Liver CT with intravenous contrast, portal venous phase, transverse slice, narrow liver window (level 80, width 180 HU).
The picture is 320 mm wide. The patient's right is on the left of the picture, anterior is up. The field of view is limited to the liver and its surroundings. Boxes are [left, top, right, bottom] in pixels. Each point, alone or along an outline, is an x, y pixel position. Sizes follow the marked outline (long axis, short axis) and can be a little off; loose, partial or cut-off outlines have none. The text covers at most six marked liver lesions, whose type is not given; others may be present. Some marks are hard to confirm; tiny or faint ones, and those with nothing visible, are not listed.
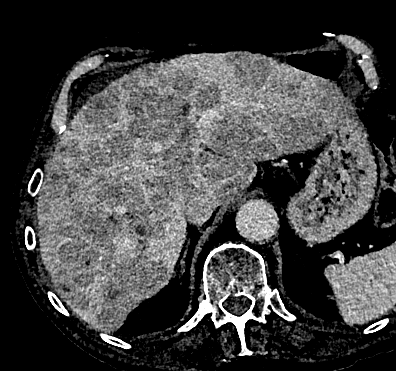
This slice shows four marked areas that join into one lesion outside it. (1a) Large hypoattenuating part, in the liver, at (152, 111). (1b) Large hypoattenuating part, in the right lobe, at (88, 257). (1c) Large hypoattenuating part in the left liver lobe, at (257, 71). (1d) 2.4 x 1.8 cm oval hypoattenuating part in the right hepatic lobe, within [96, 182, 124, 204]. Part 1a is hypoattenuating to the liver parenchyma by about 20 HU (70 versus 90 HU). It may consist of adjoining lesions.